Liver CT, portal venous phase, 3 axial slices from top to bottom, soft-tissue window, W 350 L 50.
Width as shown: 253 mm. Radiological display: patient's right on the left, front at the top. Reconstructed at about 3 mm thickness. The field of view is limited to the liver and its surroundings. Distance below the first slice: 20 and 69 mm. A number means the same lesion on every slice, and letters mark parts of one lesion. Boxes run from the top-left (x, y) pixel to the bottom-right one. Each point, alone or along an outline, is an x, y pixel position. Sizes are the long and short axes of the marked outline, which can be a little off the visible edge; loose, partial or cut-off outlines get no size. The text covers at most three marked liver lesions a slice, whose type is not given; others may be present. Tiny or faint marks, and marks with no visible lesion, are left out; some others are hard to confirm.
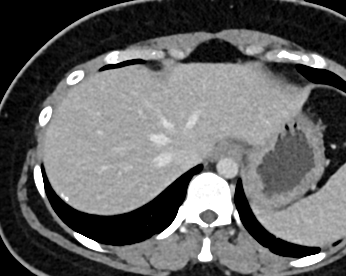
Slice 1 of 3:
(1) There is a hyperattenuating focal lesion in the right lobe, toward the back, measuring about 0.9 x 0.5 cm. At this size it is too small to characterize. Location on the image: (59, 191) to (69, 200).
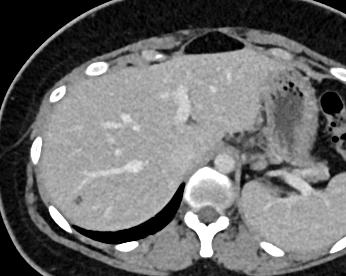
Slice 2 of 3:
(2) Hypoattenuating focal lesion in the right lobe, posteriorly, about 0.7 cm. It is too small to characterize. Location on the image: (73, 196) to (82, 204).
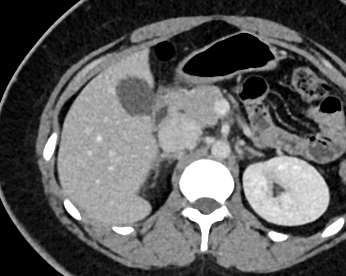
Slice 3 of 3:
No liver lesion is outlined on this slice. The liver measures about 105 HU.
Summary: Two liver lesions are marked in the scan in the right lobe.